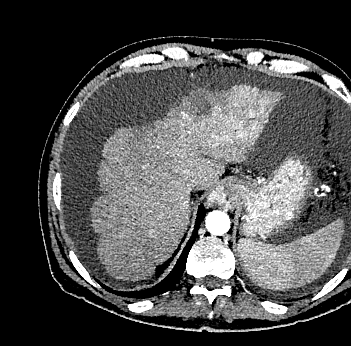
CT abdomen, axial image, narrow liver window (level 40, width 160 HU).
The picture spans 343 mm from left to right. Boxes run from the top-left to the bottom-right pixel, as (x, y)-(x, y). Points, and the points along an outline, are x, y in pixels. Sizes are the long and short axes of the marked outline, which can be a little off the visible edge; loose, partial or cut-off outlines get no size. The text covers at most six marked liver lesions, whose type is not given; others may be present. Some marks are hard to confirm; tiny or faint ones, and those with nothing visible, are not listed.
There is a hypoattenuating lesion in the left hepatic lobe, measuring about 29 by 26 mm. Its attenuation is about 35 HU; the adjacent liver is about 55 HU. Location on the image: (184, 91)-(212, 118).